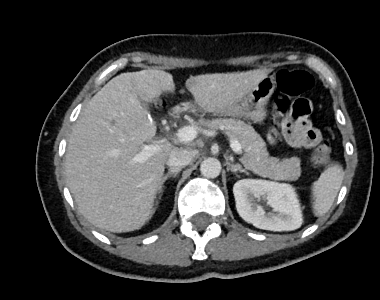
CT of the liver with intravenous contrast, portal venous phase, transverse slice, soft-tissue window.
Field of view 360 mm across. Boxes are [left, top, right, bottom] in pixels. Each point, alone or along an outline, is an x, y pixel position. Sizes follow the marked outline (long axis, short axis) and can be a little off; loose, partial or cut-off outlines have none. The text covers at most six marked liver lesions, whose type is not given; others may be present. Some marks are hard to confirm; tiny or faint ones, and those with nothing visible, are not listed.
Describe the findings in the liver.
This slice shows a hypoattenuating lesion in the right lobe, about 4 mm. At this size it is too small to characterize.
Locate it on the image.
Outline: 112,120 114,121 114,123 111,123.